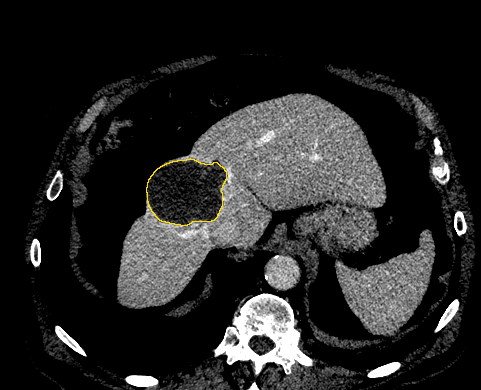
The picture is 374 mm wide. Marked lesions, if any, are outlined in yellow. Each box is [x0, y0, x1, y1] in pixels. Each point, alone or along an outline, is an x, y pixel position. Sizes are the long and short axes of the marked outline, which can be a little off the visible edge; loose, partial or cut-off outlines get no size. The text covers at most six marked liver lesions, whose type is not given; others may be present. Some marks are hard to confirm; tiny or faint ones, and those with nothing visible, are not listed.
CT abdomen, portal venous phase, transverse slice, narrow liver window (level 120, width 200 HU).
{"findings": "A hypoattenuating lesion is seen in the liver, abutting the liver capsule; it measures about 64 by 51 mm on this slice.", "appearance": "Its attenuation is about 40 HU; the adjacent liver is about 130 HU. Its margin is well defined.", "impression": "Hypoattenuating lesion in the liver, up to 6.4 cm here."}